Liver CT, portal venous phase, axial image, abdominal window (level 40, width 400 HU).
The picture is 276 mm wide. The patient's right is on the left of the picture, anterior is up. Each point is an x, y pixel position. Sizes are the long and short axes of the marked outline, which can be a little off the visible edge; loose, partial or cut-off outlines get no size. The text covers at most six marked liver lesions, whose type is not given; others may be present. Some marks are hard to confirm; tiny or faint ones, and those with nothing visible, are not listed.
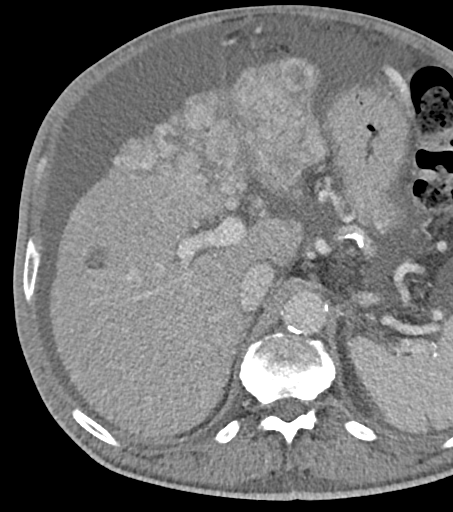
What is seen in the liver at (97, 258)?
Rounded poorly enhancing, hypoattenuating lesion in the right liver lobe, about 1.6 x 1.4 cm. It is hypoattenuating to the liver parenchyma by about 45 HU (35 versus 80 HU).
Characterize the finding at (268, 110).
Large lobulated heterogeneously enhancing lesion mostly in the left hepatic lobe. It ranges from about 45 to 110 HU. It may consist of adjoining lesions.